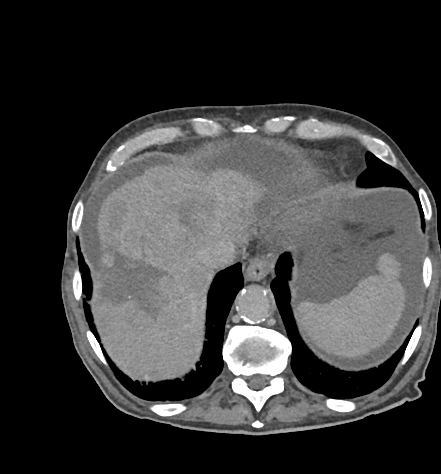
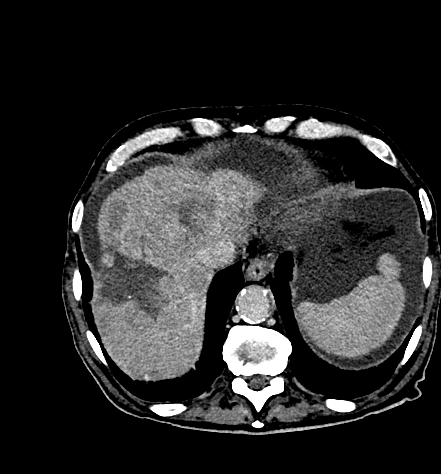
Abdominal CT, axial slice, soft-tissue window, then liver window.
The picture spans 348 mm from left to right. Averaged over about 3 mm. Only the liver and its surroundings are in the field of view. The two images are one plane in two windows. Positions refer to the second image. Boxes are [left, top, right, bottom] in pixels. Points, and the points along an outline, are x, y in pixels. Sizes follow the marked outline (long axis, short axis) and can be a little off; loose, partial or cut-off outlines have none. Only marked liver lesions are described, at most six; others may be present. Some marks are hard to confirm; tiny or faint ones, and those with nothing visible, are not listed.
At least three marked liver lesions are seen on this slice. (1) Large heterogeneous mass in the right liver lobe, abutting the liver capsule, at (150, 327). (2) Mildly hypoattenuating lesion, in the liver, at (197, 211). This slice passes near its upper end. (3) Oval mildly hypoattenuating lesion, 25 x 18 mm, in the right liver lobe, outline 115,200 124,202 127,211 121,227 117,230 112,230 108,227 105,221 104,213 107,206.